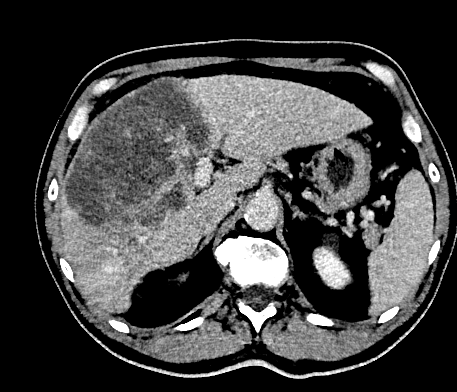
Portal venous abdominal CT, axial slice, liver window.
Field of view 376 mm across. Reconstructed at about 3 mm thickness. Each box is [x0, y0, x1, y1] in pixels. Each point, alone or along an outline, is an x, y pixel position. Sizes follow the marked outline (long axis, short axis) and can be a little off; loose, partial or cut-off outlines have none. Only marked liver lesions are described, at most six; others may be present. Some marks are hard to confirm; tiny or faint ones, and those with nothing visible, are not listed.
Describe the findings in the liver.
There is a hypoattenuating, poorly enhancing mass lesion mostly in the right hepatic lobe, measuring about 140 by 100 mm.
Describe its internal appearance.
It measures about 35 HU against about 75 HU in the liver around it.
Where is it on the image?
Its edge follows 161,78 173,79 185,87 210,130 210,143 203,150 193,149 179,140 173,151 178,168 170,183 182,184 185,205 168,212 154,226 118,221 115,230 110,231 84,223 67,202 65,184 86,134 102,114.